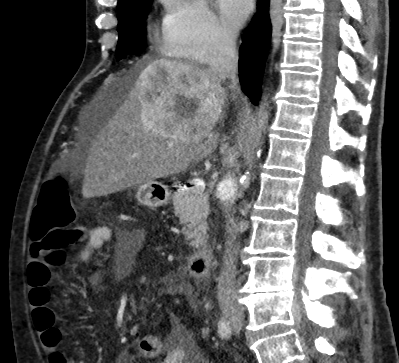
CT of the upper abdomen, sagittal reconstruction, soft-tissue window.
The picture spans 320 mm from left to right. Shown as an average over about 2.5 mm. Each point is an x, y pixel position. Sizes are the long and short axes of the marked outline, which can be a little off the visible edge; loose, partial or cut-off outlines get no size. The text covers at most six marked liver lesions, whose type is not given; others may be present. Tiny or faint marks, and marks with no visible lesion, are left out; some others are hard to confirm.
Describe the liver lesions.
Large heterogeneous mass lesion mainly in the left lobe.
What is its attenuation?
It is heterogeneous, ranging from about 25 to 115 HU.
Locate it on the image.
Location on the image: (176, 95).